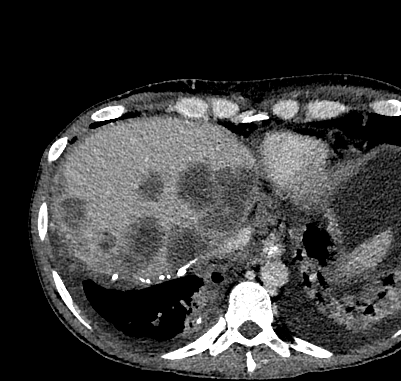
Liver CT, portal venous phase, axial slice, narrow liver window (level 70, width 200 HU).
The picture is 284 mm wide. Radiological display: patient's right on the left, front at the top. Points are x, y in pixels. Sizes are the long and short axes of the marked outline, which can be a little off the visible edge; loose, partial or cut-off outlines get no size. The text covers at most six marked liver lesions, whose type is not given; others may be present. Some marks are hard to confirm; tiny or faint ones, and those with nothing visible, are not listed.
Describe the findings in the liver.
This slice shows three marked areas, which belong to two liver lesions. (1a) Large poorly enhancing, hypoattenuating part in the liver, at (222, 198). (2) Hypoattenuating, poorly enhancing lesion, 2.4 x 2.0 cm, in the right hepatic lobe, at (72, 210). (1b) 2.1 x 1.9 cm hypoattenuating, poorly enhancing part mainly in the right lobe, at (152, 186).
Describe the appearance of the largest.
Part 1a is hypoattenuating to the liver parenchyma by about 40 HU (40 versus 80 HU). Its outline is notched, as when neighboring lesions touch.